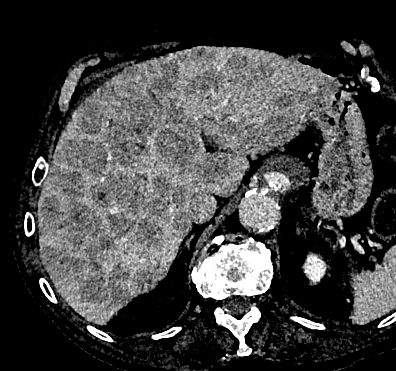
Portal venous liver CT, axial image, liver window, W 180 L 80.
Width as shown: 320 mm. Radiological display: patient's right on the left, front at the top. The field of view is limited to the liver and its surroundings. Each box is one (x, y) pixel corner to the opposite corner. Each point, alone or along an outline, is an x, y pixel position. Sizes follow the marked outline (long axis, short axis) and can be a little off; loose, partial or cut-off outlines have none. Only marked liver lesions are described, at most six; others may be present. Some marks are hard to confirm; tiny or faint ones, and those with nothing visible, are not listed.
One marked liver lesion appears as at least seven separate parts on this slice. (1a) Large hypoattenuating part, in the liver, at (133, 113). (1b) Large hypoattenuating part, in the right lobe, at (149, 209). (1c) Hypoattenuating part in the left hepatic lobe, at (250, 70). (1d) Hypoattenuating part, 30 by 25 mm, in the left hepatic lobe, outline 205,72 213,72 217,74 220,79 215,100 210,103 202,100 198,96 187,94 185,91 185,87 191,79. (1e) 17 by 14 mm hypoattenuating part in the left liver lobe, outline 282,93 289,93 292,95 294,99 293,103 284,110 278,109 274,103 275,98. (1f) Ovoid hypoattenuating part, 19 by 11 mm, in the left hepatic lobe, subcapsular, outline 200,47 204,47 211,50 213,53 212,57 204,60 193,59 190,56 190,52 193,49. Part 1a's attenuation is about 70 HU; the adjacent liver is about 90 HU. It could be a cluster of lesions or two adjacent lesions that have merged.